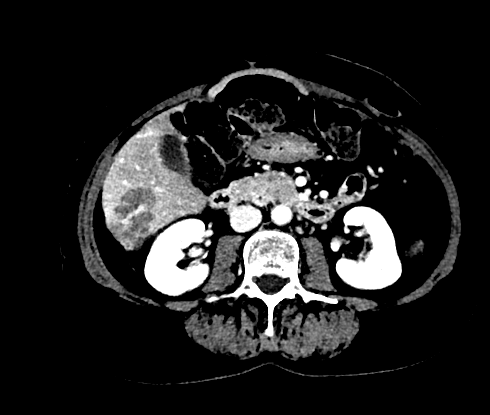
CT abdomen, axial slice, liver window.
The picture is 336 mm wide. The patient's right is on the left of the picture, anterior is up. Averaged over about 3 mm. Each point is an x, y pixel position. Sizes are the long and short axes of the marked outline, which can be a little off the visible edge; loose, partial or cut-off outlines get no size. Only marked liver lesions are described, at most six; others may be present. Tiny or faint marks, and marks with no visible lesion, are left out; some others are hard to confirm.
- Findings: There is an ovoid hypoattenuating lesion in the right liver lobe, measuring about 4.3 x 2.8 cm.
- Appearance: It measures about 80 HU against about 110 HU in the liver around it. It is heterogeneous, ranging from about 60 to 125 HU.
- Impression: Ovoid hypoattenuating lesion in the right liver lobe, 4.3 cm on this slice.